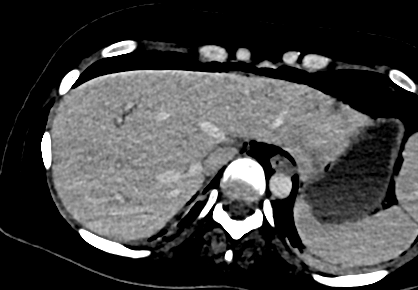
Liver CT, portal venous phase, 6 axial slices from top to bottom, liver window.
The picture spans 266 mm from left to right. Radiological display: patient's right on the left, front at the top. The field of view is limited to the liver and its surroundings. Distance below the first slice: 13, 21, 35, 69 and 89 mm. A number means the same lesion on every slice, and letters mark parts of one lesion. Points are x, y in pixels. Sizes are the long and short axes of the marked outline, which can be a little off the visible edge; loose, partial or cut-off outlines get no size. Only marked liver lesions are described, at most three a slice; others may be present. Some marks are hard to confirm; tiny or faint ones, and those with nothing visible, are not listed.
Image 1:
(1) There is a hypoattenuating lesion in the left lobe, subcapsular. Position: (335, 108).
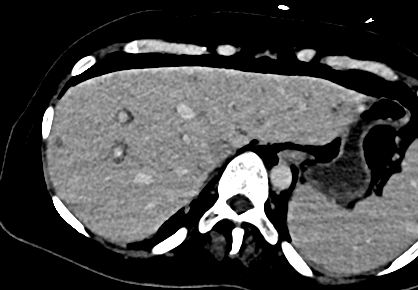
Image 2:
(2) This slice shows a hypoattenuating lesion in the right hepatic lobe. This slice passes near its upper end. Position: (59, 143).
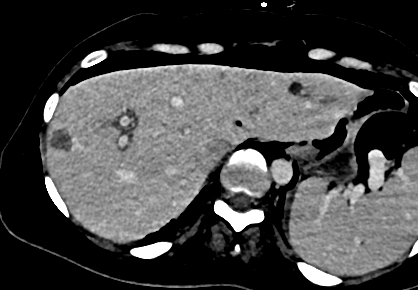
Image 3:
Two marked liver lesions are seen on this slice. (2) Round hypoattenuating, poorly enhancing lesion, 1.5 x 1.4 cm, in the right liver lobe, at (61, 141). (3) Hypoattenuating lesion, 0.9 cm, in the liver, at (295, 88). At this size, lesion 3 is too small to characterize. Lesion 2 is hypoattenuating to the liver parenchyma by about 45 HU (55 versus 100 HU).
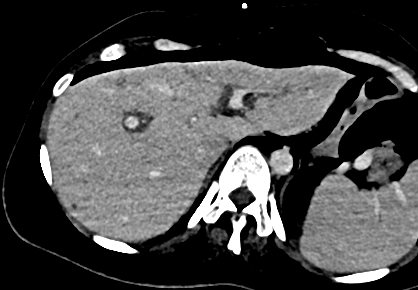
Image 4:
(4) Hypoattenuating lesion in the right liver lobe, toward the back, about 0.4 cm. It is too small to characterize. Position: (74, 207).
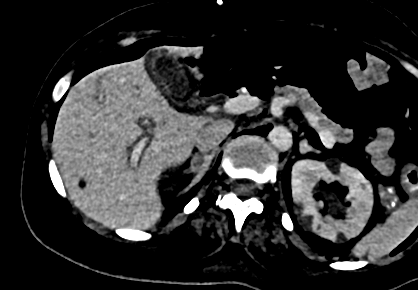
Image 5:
(5) A hypoattenuating lesion is seen in the right lobe; it measures about 0.6 cm on this slice. It is too small to characterize. Location on the image: (82, 183).
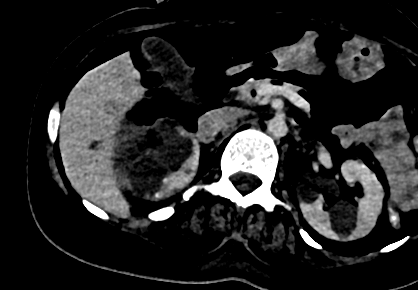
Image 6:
(6) This slice shows a hypoattenuating lesion in the right liver lobe, about 0.8 x 0.6 cm. Location on the image: (94, 145).
Impression: Six marked liver lesions are seen on these slices in both lobes. The largest spans 14 mm transverse, 15 mm anteroposterior and 13 mm craniocaudal, volume about 1.3 mL.